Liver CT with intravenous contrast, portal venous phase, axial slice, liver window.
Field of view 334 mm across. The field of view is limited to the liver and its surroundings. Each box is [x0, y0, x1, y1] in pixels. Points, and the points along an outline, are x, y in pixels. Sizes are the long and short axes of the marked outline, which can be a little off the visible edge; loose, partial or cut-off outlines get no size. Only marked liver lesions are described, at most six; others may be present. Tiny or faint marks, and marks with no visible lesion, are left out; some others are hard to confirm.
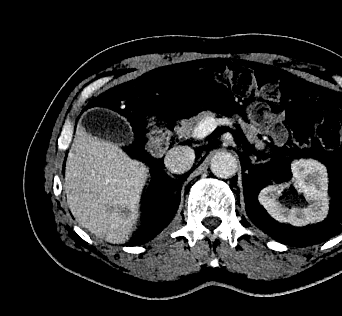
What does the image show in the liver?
This slice shows a hypoattenuating focal lesion in the right liver lobe. It is larger on the slices above.
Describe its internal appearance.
It measures about 65 HU against about 90 HU in the liver around it.
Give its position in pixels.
Position: (125, 211).